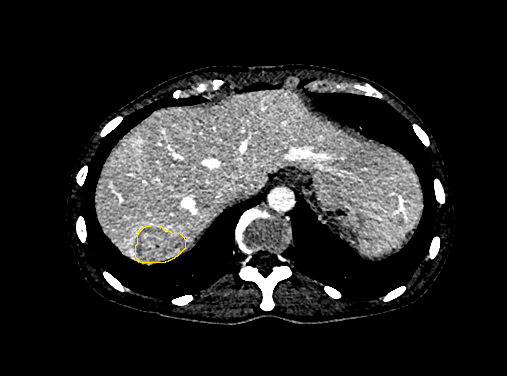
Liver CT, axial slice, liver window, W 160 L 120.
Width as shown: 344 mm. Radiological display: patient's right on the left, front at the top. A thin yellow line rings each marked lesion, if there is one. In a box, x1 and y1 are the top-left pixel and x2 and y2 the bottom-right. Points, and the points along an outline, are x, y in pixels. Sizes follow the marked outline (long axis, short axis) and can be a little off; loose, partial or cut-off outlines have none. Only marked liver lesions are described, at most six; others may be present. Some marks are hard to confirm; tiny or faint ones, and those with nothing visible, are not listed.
FINDINGS: This slice shows an oval heterogeneous mass lesion in the right hepatic lobe, posteriorly, abutting the liver capsule, about 3.5 x 2.6 cm.
Impression: Oval heterogeneous mass lesion in the right hepatic lobe, up to 3.5 cm here.